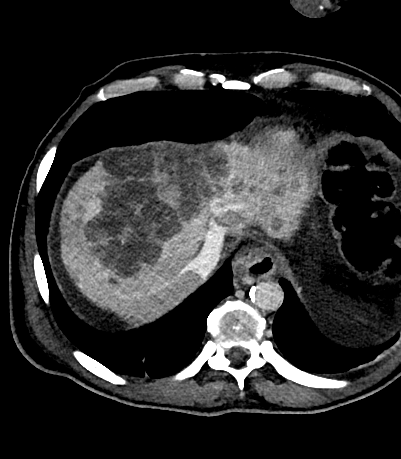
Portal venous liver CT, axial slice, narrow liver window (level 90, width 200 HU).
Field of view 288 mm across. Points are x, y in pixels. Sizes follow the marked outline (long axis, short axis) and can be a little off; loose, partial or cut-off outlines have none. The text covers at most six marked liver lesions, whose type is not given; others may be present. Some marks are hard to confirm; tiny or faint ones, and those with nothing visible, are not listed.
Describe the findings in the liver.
There are five marked areas on this slice; they are parts of two liver lesions. (1a) 12.0 x 7.8 cm hypoattenuating, poorly enhancing part in the liver, abutting the liver capsule, at (126, 235). (1b) Ovoid hypoattenuating part, 2.2 x 1.4 cm, mainly in the left lobe, at (231, 219). (1c) Hypoattenuating part in the left liver lobe, at (236, 185). (1d) Hypoattenuating part in the left lobe, at (294, 184). (2) 0.8 cm hypoattenuating focal lesion in the left lobe, at (276, 224). Lesion 2 is too small to characterize.
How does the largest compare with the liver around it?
Part 1a measures about 50 HU against about 105 HU in the liver around it.